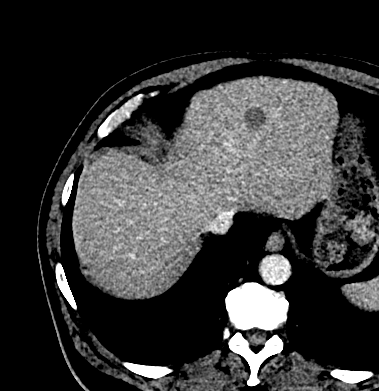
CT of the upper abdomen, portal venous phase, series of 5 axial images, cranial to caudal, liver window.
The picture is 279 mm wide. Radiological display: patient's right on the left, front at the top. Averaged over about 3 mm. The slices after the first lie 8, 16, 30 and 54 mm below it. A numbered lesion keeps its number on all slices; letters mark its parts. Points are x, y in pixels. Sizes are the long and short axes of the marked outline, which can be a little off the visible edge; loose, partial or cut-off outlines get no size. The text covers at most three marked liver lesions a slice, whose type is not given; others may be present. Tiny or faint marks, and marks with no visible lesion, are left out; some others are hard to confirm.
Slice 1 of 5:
(1) There is a poorly enhancing, hypoattenuating lesion in the left liver lobe, measuring about 18 x 16 mm. It measures about 45 HU against about 85 HU in the liver around it.
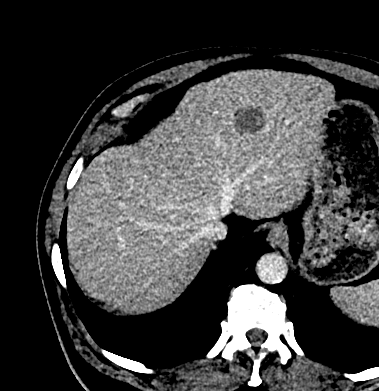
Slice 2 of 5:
(1) A rounded poorly enhancing, hypoattenuating focal lesion is seen in the left hepatic lobe; it measures about 24 x 20 mm on this slice. It measures about 40 HU against about 85 HU in the liver around it.
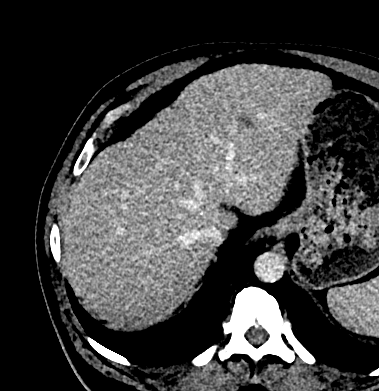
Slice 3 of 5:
(1) This slice shows a rounded poorly enhancing, hypoattenuating focal lesion in the left liver lobe. It is larger on the slices above. It measures about 50 HU against about 90 HU in the liver around it. It lies at (246, 121).
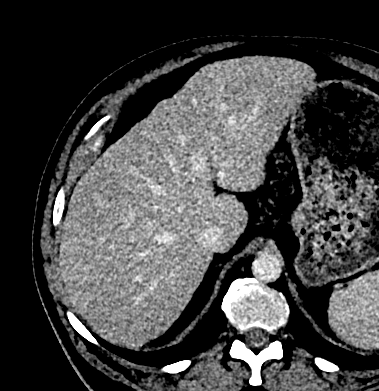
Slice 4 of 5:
No liver lesion is outlined on this slice. Liver attenuation is about 80 HU.
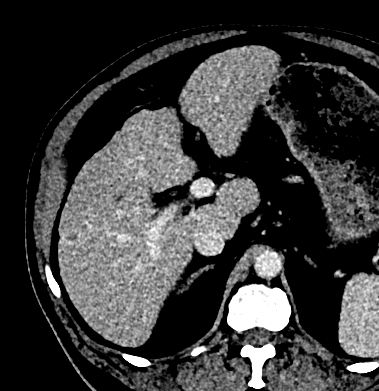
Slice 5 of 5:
(2) Hypoattenuating lesion in the right liver lobe. Location on the image: (67, 239).
Conclusion: The scan holds two marked liver lesions in both lobes. The largest has a longest axial diameter of 24 mm over all slices, spans 24 mm from top to bottom and holds about 5.6 mL.